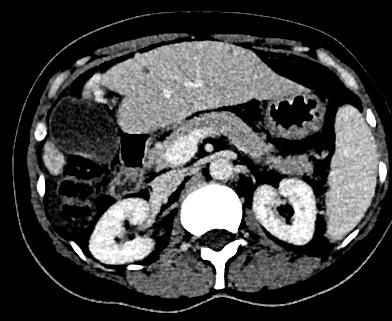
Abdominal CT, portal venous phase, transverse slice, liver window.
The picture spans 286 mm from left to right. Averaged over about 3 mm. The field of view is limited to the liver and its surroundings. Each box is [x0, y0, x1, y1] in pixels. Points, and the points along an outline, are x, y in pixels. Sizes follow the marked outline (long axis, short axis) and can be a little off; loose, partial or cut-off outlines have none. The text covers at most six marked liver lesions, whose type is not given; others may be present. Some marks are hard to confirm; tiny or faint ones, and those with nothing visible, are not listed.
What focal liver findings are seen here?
A hypoattenuating focal lesion is seen in the liver. It is larger on the slices below.
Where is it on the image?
Position: (145, 69).